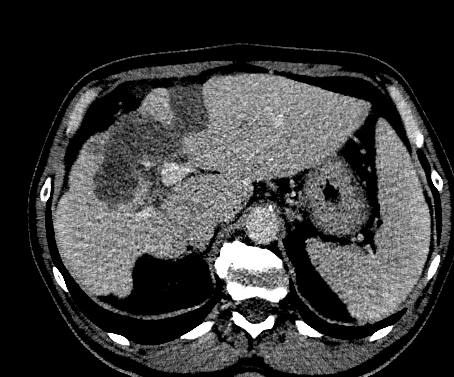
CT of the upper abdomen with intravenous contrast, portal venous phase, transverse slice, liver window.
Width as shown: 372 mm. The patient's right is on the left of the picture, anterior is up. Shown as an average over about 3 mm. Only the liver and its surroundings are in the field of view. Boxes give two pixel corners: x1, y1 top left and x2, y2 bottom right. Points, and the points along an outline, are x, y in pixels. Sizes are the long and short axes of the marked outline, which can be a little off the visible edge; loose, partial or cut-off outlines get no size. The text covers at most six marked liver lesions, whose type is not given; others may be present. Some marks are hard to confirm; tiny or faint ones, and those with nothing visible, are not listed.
This slice shows a poorly enhancing, hypoattenuating mass lesion mainly in the right lobe, about 122 x 56 mm overall. It is hypoattenuating to the liver parenchyma by about 50 HU (50 versus 100 HU). Its outline is notched, as when neighboring lesions touch. Its edge follows 180,87 194,87 202,94 206,118 203,127 182,136 182,155 178,159 145,162 144,179 133,198 109,206 94,193 93,175 98,159 87,150 87,143 103,136 129,114 149,116 170,125 174,118 172,95.